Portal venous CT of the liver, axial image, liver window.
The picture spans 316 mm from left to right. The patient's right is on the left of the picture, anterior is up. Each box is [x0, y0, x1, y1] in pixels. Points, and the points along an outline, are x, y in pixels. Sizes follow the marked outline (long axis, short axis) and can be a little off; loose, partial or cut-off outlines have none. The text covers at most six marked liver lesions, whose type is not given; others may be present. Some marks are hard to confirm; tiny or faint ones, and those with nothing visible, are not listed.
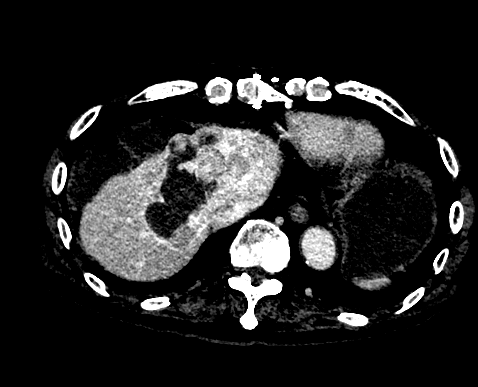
There is a large lobulated hypoattenuating lesion mainly in the right lobe. Its attenuation is about 90 HU; the adjacent liver is about 140 HU. It is partially enhancing. It could be a cluster of lesions or two adjacent lesions that have merged. It lies at (195, 166).